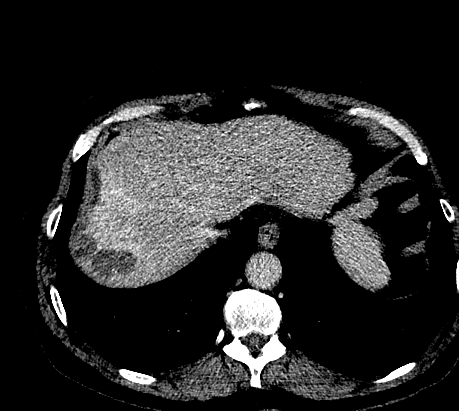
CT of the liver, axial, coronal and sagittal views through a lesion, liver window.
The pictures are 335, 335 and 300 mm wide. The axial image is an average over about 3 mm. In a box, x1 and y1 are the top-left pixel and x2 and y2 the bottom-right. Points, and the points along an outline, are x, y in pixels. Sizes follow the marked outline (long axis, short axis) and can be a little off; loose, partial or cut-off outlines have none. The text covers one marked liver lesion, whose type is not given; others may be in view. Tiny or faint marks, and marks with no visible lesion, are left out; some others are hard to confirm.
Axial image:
This slice shows a hypoattenuating focal lesion in the right hepatic lobe. It is hypoattenuating to the liver parenchyma by about 45 HU (40 versus 85 HU). Position: (92, 198).
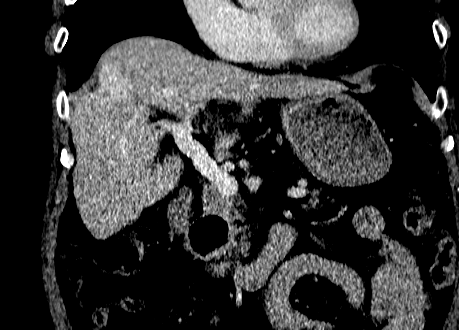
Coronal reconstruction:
It lies at (92, 84).
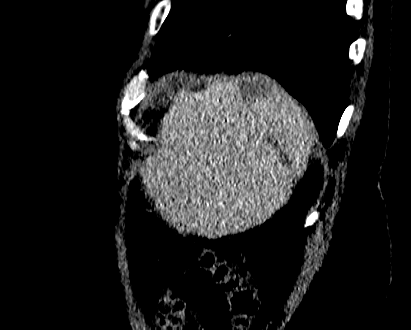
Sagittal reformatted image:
11 x 10 mm. Position: x1=190 y1=79 x2=204 y2=91.
Conclusion: Hypoattenuating focal lesion in the right hepatic lobe.